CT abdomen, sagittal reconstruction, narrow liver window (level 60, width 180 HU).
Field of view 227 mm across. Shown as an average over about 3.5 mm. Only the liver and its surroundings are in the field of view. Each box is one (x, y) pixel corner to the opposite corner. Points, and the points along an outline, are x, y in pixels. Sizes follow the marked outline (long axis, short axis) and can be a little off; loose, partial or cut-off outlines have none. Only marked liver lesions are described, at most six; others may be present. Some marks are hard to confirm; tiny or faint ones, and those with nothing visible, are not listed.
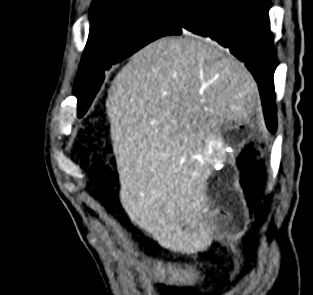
FINDINGS: This plane shows a hyperattenuating lesion in the right hepatic lobe, toward the back. It measures about 100 HU against about 80 HU in the liver around it. Position: (217, 152).
Impression: Hyperattenuating lesion in the right hepatic lobe.